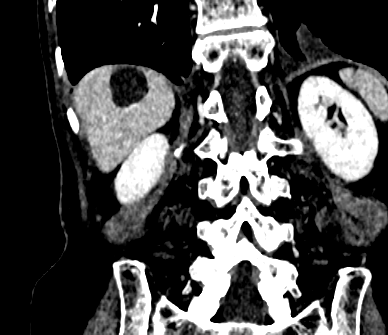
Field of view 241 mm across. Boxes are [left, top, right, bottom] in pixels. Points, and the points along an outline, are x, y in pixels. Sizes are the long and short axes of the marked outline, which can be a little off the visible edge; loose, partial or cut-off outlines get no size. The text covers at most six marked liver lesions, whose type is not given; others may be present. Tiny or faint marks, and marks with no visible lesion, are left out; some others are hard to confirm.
Abdominal CT, portal venous phase, coronal reformatted image, liver window, W 160 L 80.
- Findings: This plane shows a round hypoattenuating focal lesion in the right lobe, about 2.6 x 2.4 cm.
- Appearance: It is hypoattenuating to the liver parenchyma by about 100 HU (10 versus 110 HU). It is well circumscribed.
- Position: [111, 68, 146, 107].
- Impression: Round hypoattenuating focal lesion in the right lobe, 2.6 cm on this plane.